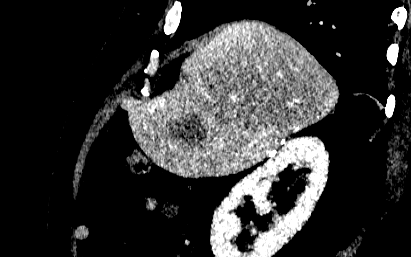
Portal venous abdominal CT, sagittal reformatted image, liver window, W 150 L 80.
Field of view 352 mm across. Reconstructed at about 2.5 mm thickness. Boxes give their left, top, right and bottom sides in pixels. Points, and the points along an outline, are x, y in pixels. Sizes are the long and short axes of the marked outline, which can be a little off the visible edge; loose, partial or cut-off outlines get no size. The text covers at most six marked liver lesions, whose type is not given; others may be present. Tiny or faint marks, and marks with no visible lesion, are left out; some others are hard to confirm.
There is a rounded hypoattenuating, poorly enhancing mass lesion mostly in the right hepatic lobe, measuring about 3.4 x 3.0 cm. Its attenuation is about 50 HU; the adjacent liver is about 95 HU. Outline: (189, 110) (197, 113) (203, 119) (206, 130) (205, 137) (202, 142) (195, 146) (185, 146) (181, 144) (170, 136) (168, 129) (168, 123) (171, 119) (180, 115) (182, 112).